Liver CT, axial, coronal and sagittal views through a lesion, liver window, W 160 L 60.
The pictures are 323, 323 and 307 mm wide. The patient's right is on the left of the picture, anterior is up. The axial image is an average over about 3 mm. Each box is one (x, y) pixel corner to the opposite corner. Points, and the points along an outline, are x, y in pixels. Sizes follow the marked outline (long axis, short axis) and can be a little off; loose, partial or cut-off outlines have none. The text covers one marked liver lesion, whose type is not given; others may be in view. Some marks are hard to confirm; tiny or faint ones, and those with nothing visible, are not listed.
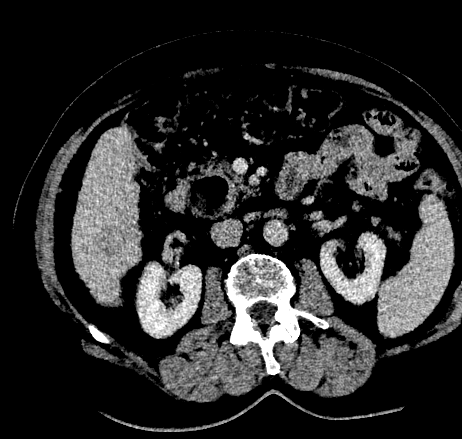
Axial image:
This slice shows a round mildly hypoattenuating lesion in the right liver lobe, about 21 by 20 mm. Its attenuation is about 70 HU; the adjacent liver is about 80 HU. Position: (96, 228) to (124, 255).
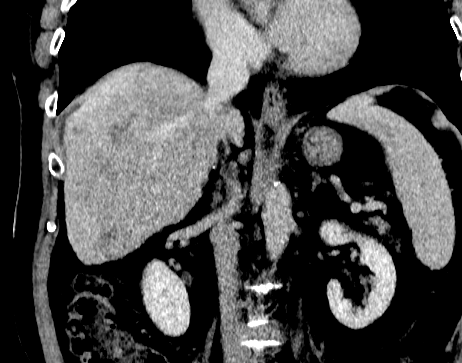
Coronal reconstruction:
22 by 20 mm. Location on the image: (96, 227) to (124, 258).
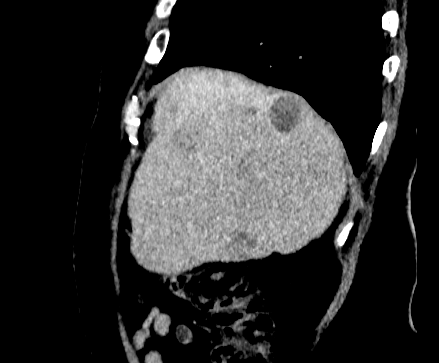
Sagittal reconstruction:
Location on the image: (242, 242).
Impression: Round mildly hypoattenuating lesion in the right liver lobe.